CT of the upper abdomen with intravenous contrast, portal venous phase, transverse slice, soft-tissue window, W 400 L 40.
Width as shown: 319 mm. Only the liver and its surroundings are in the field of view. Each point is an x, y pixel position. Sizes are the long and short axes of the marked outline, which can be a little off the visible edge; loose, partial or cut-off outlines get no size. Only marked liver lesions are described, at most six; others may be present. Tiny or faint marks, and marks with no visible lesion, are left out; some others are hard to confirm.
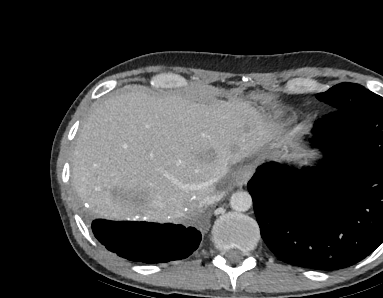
Findings: Four marked liver lesions are seen on this slice. (1) Hypoattenuating lesion, in the right liver lobe, toward the back, at (135, 201). (2) Hypoattenuating lesion, 1.8 x 1.4 cm, in the liver, at (208, 155). (3) 0.9 cm hypoattenuating lesion in the liver, at (234, 149). (4) 0.6 cm hypoattenuating lesion in the left lobe, at (246, 128). At this size, lesions 3 and 4 are too small to characterize. Lesion 1 is hypoattenuating to the liver parenchyma by about 25 HU (70 versus 95 HU).
Summary: Multiple liver lesions in both lobes. All are hypoattenuating to the liver.